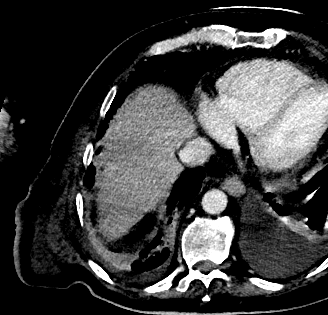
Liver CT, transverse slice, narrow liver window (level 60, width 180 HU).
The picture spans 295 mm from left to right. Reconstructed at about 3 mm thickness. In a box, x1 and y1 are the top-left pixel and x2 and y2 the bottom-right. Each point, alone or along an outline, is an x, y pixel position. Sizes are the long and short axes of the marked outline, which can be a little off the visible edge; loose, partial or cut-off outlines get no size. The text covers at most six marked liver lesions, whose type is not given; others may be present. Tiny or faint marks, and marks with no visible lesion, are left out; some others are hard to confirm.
No marked lesion here.